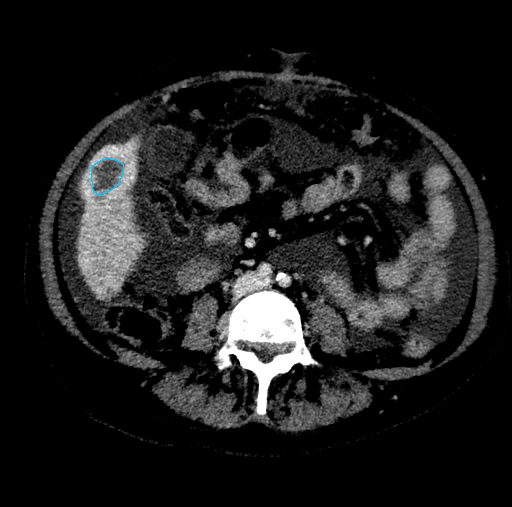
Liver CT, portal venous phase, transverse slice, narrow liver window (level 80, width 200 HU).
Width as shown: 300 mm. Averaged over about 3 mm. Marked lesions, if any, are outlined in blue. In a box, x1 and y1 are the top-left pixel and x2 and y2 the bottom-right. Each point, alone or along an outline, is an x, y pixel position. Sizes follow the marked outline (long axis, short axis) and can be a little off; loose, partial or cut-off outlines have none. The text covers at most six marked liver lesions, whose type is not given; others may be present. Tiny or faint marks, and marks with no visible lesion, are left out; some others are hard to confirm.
Findings: This slice shows an oval poorly enhancing, hypoattenuating lesion in the right hepatic lobe, about 2.2 x 1.7 cm. It is hypoattenuating to the liver parenchyma by about 65 HU (45 versus 110 HU). Its margin is well defined.
Summary: Oval poorly enhancing, hypoattenuating lesion in the right hepatic lobe, 2.2 cm on this slice.